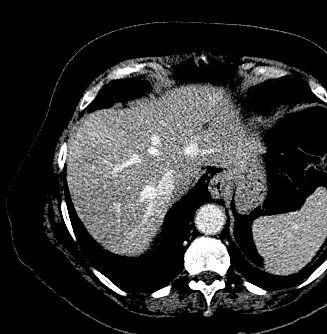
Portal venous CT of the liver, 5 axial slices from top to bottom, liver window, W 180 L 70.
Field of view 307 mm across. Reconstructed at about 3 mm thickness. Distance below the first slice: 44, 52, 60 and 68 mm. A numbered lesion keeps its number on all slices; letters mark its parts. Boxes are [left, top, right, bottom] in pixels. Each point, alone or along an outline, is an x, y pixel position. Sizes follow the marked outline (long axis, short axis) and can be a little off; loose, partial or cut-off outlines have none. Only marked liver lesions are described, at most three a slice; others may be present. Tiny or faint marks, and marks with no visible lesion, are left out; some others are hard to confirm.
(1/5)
(1) Hypoattenuating focal lesion in the left lobe, about 6 mm. At this size it is too small to characterize. Position: [203, 123, 207, 128].
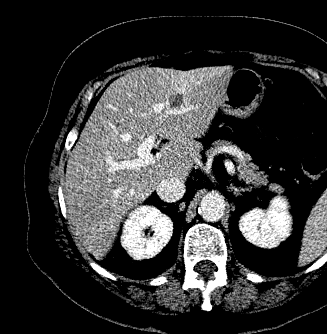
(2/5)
(2) This slice shows a round poorly enhancing, hypoattenuating lesion in the left lobe, about 15 x 13 mm. It measures about 40 HU against about 95 HU in the liver around it. Its bounding box is [169, 94, 182, 107].
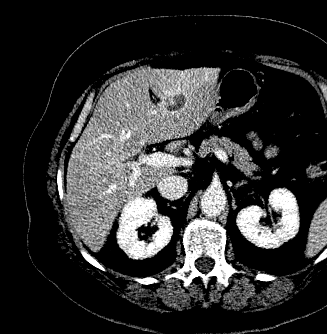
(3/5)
(2) Oval hypoattenuating, poorly enhancing lesion in the left liver lobe, about 19 x 14 mm. It is hypoattenuating to the liver parenchyma by about 40 HU (50 versus 90 HU). It lies within [166, 94, 184, 110].
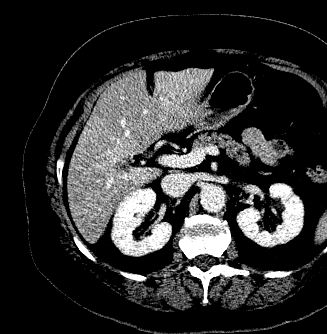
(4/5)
(3) This slice shows a hypoattenuating focal lesion in the right liver lobe. It is hypoattenuating to the liver parenchyma by about 60 HU (35 versus 95 HU). It lies at (119, 166).
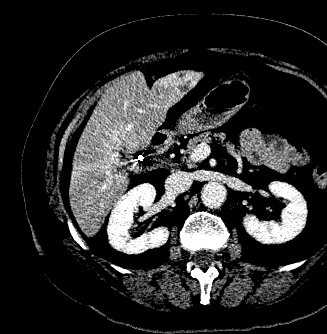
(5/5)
Three focal liver lesions are marked on this slice. (3) Hypoattenuating lesion, in the right liver lobe, at (118, 168). (4) Hypoattenuating focal lesion in the left liver lobe, at (184, 87). (5) Hypoattenuating lesion, 5 mm, in the left hepatic lobe, subcapsular, within [179, 72, 183, 76]. At this size, lesion 5 is too small to characterize.
Conclusion: These slices show five marked liver lesions in both lobes.